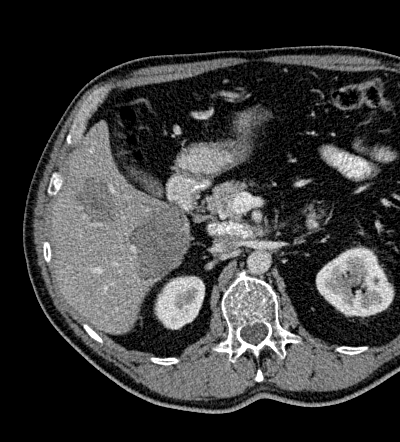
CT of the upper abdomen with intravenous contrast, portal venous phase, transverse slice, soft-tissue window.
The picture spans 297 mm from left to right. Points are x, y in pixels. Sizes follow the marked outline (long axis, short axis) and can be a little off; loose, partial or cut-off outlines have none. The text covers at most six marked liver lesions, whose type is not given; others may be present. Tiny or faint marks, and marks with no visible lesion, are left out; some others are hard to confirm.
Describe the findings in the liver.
This slice shows two marked liver lesions. (1) Ovoid hypoattenuating, poorly enhancing lesion, 56 by 42 mm, mainly in the right lobe, abutting the liver capsule, at (160, 239). (2) 37 by 28 mm poorly enhancing, hypoattenuating mass in the right liver lobe, at (97, 205).
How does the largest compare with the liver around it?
Lesion 1 measures about 50 HU against about 85 HU in the liver around it.